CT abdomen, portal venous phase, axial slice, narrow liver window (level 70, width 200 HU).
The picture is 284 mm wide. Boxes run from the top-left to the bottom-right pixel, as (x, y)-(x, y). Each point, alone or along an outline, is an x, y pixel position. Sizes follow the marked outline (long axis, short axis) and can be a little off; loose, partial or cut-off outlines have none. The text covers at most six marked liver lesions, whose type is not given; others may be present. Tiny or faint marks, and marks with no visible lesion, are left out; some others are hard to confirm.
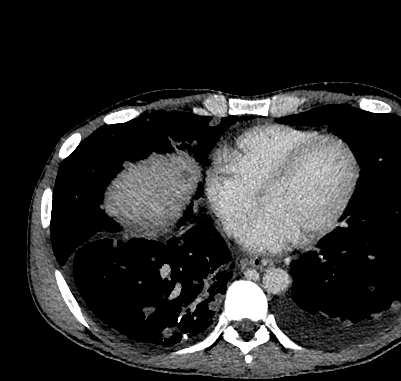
FINDINGS: A hypoattenuating focal lesion is seen in the liver. This slice passes near its upper end. Position: (185, 174).
Conclusion: Hypoattenuating focal lesion in the liver.